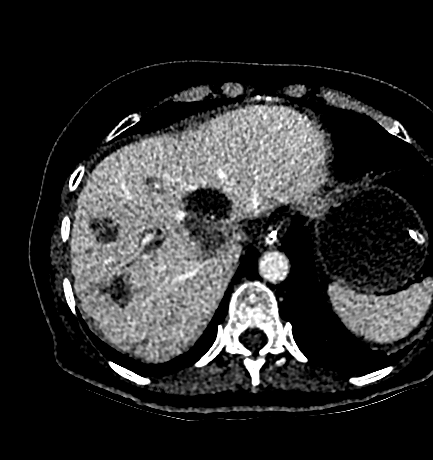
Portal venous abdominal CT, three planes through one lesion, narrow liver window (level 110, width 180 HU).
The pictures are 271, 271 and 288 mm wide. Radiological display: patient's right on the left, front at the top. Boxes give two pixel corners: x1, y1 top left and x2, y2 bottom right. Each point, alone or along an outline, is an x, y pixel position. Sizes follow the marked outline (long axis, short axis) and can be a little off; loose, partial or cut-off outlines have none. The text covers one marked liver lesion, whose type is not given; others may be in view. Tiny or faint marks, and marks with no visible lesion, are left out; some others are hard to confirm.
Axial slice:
There is a round hypoattenuating lesion in the right hepatic lobe, toward the back, measuring about 22 by 21 mm. It is hypoattenuating to the liver parenchyma by about 65 HU (55 versus 120 HU). It is partially enhancing, ranging from about 25 to 95 HU. Outline: 120,273 125,274 130,278 133,288 130,300 123,307 113,303 100,292 102,285 106,281 113,275.
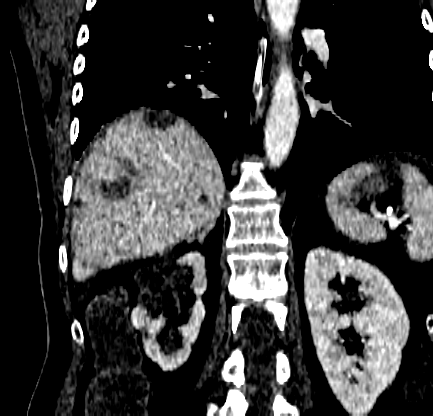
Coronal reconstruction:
Position: (117, 189).
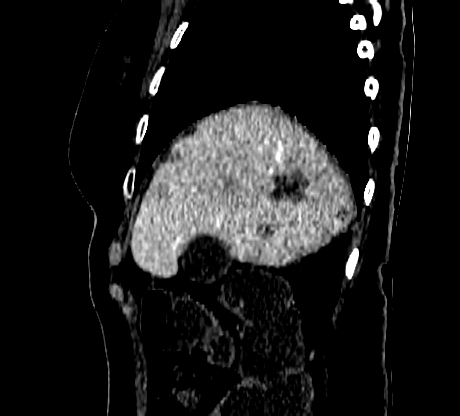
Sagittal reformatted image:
25 by 23 mm. Its edge follows 288,170 297,170 298,173 302,173 307,182 303,197 301,198 301,201 297,202 297,204 286,204 285,201 272,201 271,192 274,188 273,176 277,176 278,173 287,173.
IMPRESSION: Round hypoattenuating lesion in the right hepatic lobe.